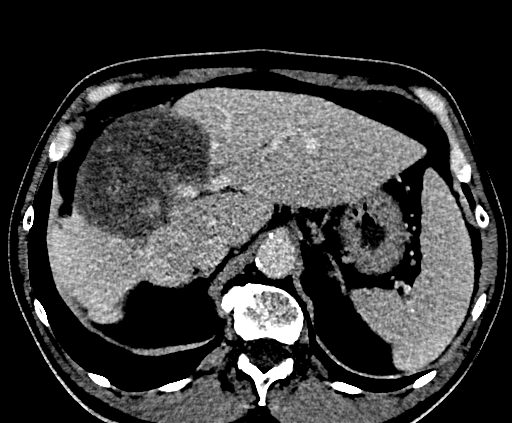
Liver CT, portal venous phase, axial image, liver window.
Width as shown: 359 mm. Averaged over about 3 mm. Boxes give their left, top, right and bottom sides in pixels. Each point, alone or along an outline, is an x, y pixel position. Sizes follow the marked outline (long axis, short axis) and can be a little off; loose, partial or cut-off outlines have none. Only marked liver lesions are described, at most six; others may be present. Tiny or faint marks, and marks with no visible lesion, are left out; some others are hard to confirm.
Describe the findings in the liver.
Poorly enhancing, hypoattenuating mass lesion mainly in the right lobe, subcapsular, about 10.5 x 7.9 cm.
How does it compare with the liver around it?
It measures about 40 HU against about 95 HU in the liver around it.
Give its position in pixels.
It lies within left=76, top=109, right=209, bottom=241.